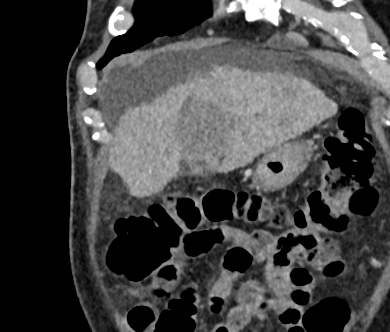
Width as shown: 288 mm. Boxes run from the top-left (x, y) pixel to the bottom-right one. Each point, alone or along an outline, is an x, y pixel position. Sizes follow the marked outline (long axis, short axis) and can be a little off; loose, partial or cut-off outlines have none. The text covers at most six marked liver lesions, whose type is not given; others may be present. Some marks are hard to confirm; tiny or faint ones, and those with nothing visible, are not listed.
Abdominal CT, coronal reconstruction, abdominal window (level 50, width 350 HU).
Description: There is a hypoattenuating lesion in the left liver lobe, measuring about 56 by 46 mm. It measures about 55 HU against about 85 HU in the liver around it. Position: (173, 95) to (234, 170).
Conclusion: Hypoattenuating lesion in the left liver lobe, 5.6 cm on this plane.